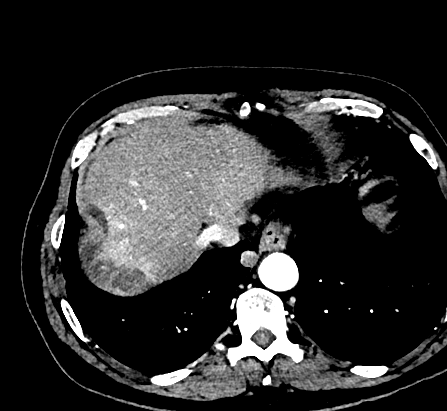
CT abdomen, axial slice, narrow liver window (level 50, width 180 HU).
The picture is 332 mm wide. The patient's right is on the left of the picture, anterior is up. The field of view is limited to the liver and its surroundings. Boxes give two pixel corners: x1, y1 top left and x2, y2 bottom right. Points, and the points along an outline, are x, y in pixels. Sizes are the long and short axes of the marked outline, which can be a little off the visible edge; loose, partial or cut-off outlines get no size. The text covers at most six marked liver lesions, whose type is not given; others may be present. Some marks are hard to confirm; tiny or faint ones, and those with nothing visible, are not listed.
{"findings": "This slice shows a hypoattenuating mass in the right lobe, subcapsular, about 44 by 20 mm.", "appearance": "It measures about 40 HU against about 85 HU in the liver around it.", "position": "x1=88 y1=258 x2=145 y2=291.", "impression": "Hypoattenuating mass in the right lobe, 4.4 cm on this slice."}